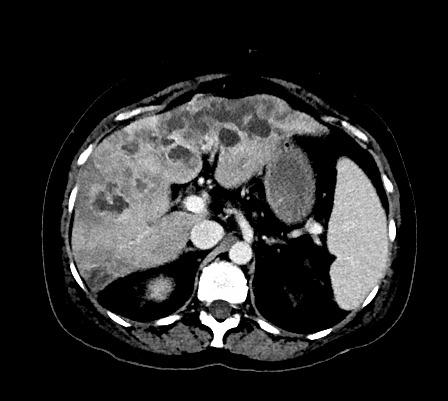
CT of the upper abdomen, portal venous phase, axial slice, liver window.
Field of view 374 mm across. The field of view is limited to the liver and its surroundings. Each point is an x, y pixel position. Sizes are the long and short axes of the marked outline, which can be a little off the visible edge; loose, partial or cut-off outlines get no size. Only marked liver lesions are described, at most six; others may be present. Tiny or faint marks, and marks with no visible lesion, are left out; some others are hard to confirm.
- Findings: At least four marked liver lesions are seen on this slice. (1) Large hypoattenuating lesion mainly in the left lobe, subcapsular, at (177, 137). (2) Lobulated hypoattenuating mass lesion in the right lobe, 50 x 28 mm overall, at (114, 198). (3) Hypoattenuating lesion, in the right lobe, toward the back, subcapsular, at (98, 277). It is larger on the slices above. (4) 19 x 16 mm round hypoattenuating focal lesion in the left liver lobe, at (228, 138).
- Appearance: Lesion 1's attenuation is about 45 HU; the adjacent liver is about 80 HU. It is partially enhancing, ranging from about 15 to 85 HU. It could be a cluster of lesions or two adjacent lesions that have merged.
- Impression: Multiple liver lesions in both lobes. All are hypoattenuating to the liver.